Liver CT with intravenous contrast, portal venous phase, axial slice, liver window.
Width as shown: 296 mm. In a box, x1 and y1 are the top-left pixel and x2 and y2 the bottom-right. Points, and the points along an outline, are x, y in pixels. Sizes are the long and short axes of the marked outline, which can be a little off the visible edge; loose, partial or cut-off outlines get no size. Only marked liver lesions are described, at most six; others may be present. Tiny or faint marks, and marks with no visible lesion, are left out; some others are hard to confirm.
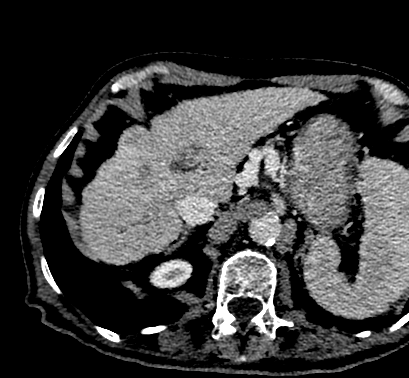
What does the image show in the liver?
This slice shows a hypoattenuating lesion in the liver.
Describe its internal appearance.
It measures about 65 HU against about 95 HU in the liver around it.
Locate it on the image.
It lies at (188, 156).